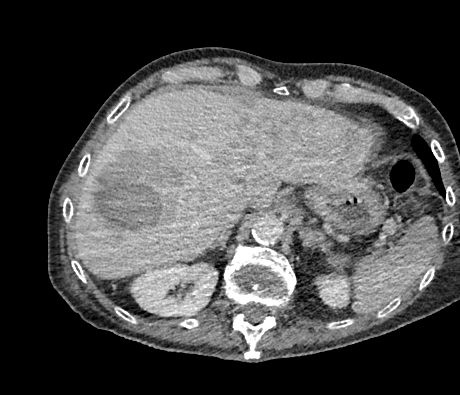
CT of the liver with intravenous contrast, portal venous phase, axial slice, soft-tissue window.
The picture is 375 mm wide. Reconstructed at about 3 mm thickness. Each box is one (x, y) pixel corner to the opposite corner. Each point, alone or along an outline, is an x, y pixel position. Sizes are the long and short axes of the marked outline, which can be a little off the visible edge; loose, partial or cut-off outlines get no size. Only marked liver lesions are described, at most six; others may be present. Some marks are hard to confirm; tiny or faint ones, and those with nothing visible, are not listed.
Findings: At least two marked liver lesions are seen on this slice. (1) 80 x 67 mm hypoattenuating mass lesion in the right liver lobe, outline 128,145 134,146 141,152 147,152 154,149 162,150 182,172 182,180 179,185 152,184 160,196 165,211 160,220 154,225 144,225 135,230 106,226 103,220 92,209 91,193 95,187 96,177 105,167 114,162. (2) Large mass with heterogeneous contrast enhancement in the left liver lobe, at (257, 130). Lesion 1's attenuation is about 70 HU; the adjacent liver is about 115 HU. It enhances only in part, measuring from about 30 to 100 HU.
Conclusion: Multiple liver lesions in both lobes.